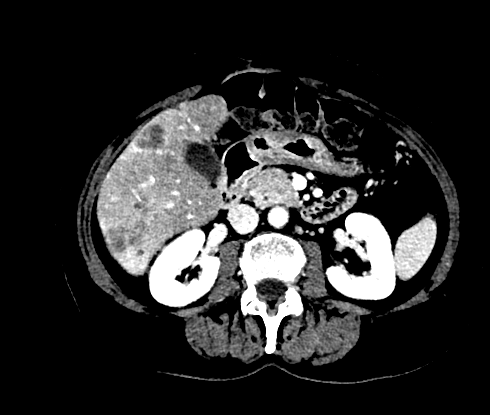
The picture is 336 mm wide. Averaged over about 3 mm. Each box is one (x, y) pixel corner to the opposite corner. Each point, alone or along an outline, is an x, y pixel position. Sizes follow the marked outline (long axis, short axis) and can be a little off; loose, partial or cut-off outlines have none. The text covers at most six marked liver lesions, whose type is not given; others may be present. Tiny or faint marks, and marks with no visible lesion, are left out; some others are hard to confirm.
CT of the upper abdomen, transverse slice, liver window, W 160 L 80.
- Findings: At least two marked liver lesions are seen on this slice. (1) Mildly hypoattenuating lesion in the right hepatic lobe, at (135, 231). (2) Round hypoattenuating focal lesion, 2.1 x 1.8 cm, in the right lobe, toward the front, within (137, 125) to (163, 150).
- Appearance: Lesion 1 measures about 95 HU against about 110 HU in the liver around it. Its outline is notched, as when neighboring lesions touch.
- Impression: Multiple liver lesions in the right lobe.